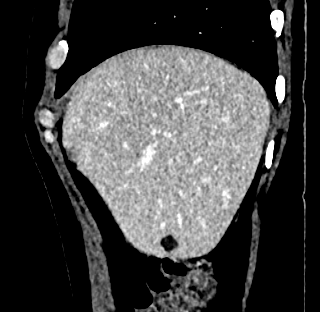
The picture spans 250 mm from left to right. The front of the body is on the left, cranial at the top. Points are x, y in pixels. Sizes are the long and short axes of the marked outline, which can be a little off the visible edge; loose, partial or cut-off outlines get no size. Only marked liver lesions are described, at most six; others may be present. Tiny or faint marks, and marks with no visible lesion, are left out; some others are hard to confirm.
CT of the liver with intravenous contrast, portal venous phase, sagittal reformatted image, liver window, W 150 L 80.
{"findings": "A round hypoattenuating focal lesion is seen in the right lobe; it measures about 13 x 12 mm on this plane.", "appearance": "It is hypoattenuating to the liver parenchyma by about 100 HU (10 versus 110 HU). Its margin is well defined.", "position": "(169, 243).", "impression": "Round hypoattenuating focal lesion, 1.3 cm, in the right lobe."}